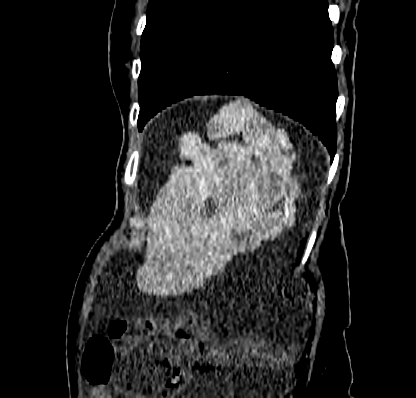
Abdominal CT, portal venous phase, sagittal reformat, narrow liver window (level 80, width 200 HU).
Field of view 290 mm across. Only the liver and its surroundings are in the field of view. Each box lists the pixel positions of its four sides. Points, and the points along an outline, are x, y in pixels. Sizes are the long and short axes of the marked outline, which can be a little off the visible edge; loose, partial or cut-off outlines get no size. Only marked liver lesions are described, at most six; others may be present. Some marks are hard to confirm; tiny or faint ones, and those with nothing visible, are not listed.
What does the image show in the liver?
There are at least six marked areas on this plane; they are parts of at least four liver lesions. (1) Hypoattenuating lesion, in the right lobe, posteriorly, at (278, 187). (2a) Hypoattenuating part, in the right lobe, at (211, 207). Only its margin lies in this plane. (2b) Faintly hypoattenuating part in the right liver lobe, at (217, 128). Only its margin lies in this plane. (3) Poorly enhancing, hypoattenuating focal lesion, 13 x 9 mm, in the right liver lobe, within left=235, top=232, right=252, bottom=245. (4) Hypoattenuating lesion in the right hepatic lobe, posteriorly, at (276, 208). Only its margin lies in this plane. (2c) Hypoattenuating part in the right lobe, at (223, 162). Only its margin lies in this plane.
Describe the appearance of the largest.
Lesion 1's attenuation is about 80 HU; the adjacent liver is about 100 HU. Its outline is notched, as when neighboring lesions touch.